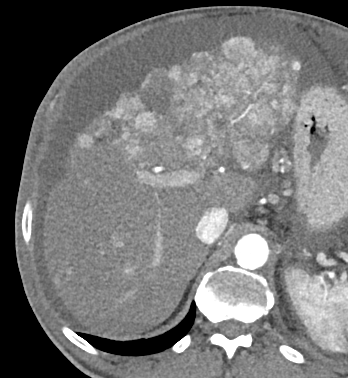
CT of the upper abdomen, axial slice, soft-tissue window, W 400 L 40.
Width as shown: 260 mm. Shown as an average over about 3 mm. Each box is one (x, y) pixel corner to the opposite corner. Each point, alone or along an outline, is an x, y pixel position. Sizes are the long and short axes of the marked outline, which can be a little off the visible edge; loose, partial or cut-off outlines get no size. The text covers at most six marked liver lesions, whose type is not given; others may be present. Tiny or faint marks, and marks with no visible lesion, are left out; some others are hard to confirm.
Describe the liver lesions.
Large hyperattenuating lesion in the liver.
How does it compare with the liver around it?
Its attenuation is about 75 HU; the adjacent liver is about 25 HU. It is heterogeneous, ranging from about 35 to 125 HU.
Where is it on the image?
Location on the image: (228, 102).